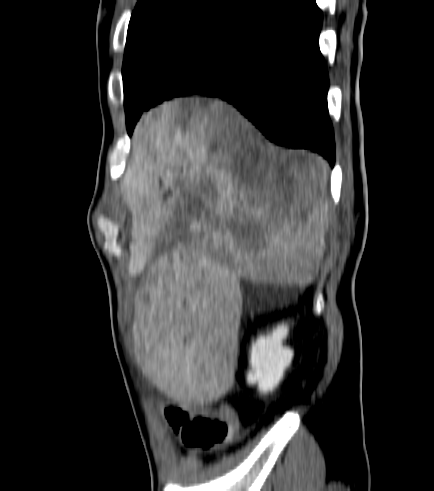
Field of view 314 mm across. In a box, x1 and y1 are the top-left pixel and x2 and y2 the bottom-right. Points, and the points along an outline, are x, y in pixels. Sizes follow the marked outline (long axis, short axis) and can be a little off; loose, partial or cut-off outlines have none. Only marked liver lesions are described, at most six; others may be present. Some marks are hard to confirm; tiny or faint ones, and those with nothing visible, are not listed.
Abdominal CT, sagittal reformat, liver window.
There are at least three marked areas on this plane; they are parts of at least two liver lesions. (1a) Large hypoattenuating part in the right hepatic lobe, abutting the liver capsule, at (276, 189). (1b) Slightly hypoattenuating part in the right liver lobe, at (218, 254). (2) 10 by 8 mm mildly hypoattenuating lesion in the right liver lobe, outline 142,291 148,291 148,293 150,294 147,303 144,303 144,301 141,300 140,294 142,293. Part 1a is hypoattenuating to the liver parenchyma by about 25 HU (50 versus 75 HU). It could be a cluster of lesions or two adjacent lesions that have merged.